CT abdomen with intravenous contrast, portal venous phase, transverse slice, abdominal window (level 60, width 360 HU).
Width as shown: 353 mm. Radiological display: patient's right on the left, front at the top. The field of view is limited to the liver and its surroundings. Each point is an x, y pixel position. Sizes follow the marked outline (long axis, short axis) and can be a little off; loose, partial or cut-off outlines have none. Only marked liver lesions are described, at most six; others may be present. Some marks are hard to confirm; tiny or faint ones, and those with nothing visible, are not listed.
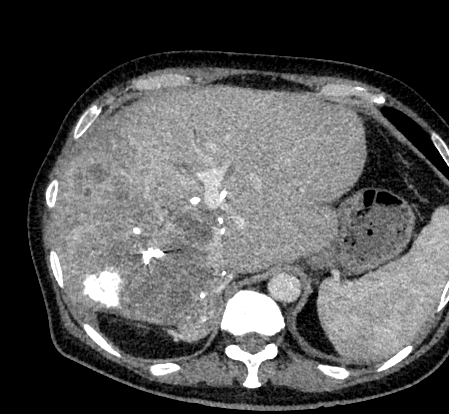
{"findings": "There is a large heterogeneous lesion mainly in the right lobe.", "appearance": "A markedly hyperattenuating focus of over 500 HU lies within it.", "position": "(126, 257).", "impression": "Large heterogeneous lesion mainly in the right lobe on this slice."}